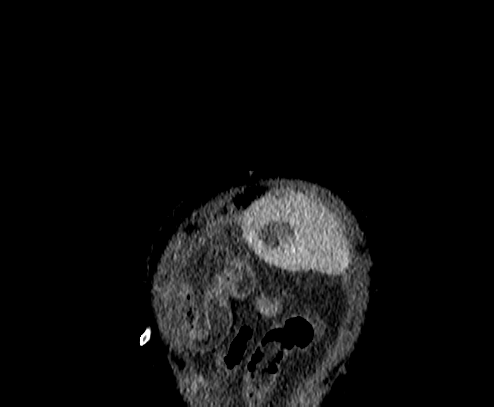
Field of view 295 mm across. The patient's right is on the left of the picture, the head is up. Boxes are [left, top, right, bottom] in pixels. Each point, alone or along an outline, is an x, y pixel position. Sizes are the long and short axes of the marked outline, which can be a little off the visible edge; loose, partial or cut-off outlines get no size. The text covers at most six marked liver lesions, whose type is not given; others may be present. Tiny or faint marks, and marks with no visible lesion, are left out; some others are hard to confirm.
Liver CT with intravenous contrast, portal venous phase, coronal reconstruction, narrow liver window (level 90, width 200 HU).
{"findings": "There is a hypoattenuating focal lesion in the left lobe.", "appearance": "Its attenuation is about 65 HU; the adjacent liver is about 105 HU. It shows heterogeneous contrast enhancement, from about 40 to 100 HU.", "position": "It lies at (274, 236).", "impression": "Hypoattenuating focal lesion in the left lobe on this plane."}